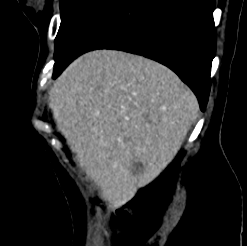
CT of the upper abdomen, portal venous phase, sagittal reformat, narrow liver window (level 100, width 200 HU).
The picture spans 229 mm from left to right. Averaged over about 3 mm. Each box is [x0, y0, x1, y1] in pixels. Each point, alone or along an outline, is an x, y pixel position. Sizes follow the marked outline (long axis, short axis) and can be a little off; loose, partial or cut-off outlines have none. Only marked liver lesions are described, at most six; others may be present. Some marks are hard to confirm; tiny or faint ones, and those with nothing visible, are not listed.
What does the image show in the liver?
A rounded hypoattenuating focal lesion is seen in the right liver lobe; it measures about 15 by 14 mm on this plane.
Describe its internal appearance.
It is hypoattenuating to the liver parenchyma by about 35 HU (80 versus 115 HU).
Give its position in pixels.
Outline: 133,161 140,161 144,165 144,170 141,174 133,175 130,172 129,167.